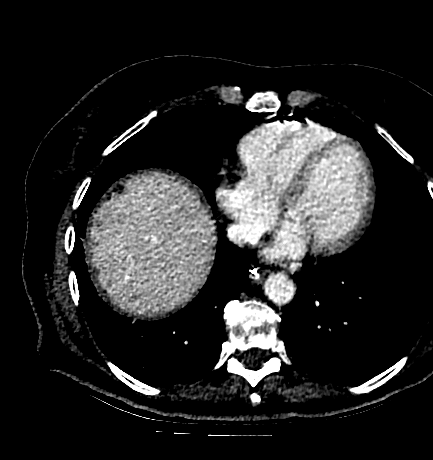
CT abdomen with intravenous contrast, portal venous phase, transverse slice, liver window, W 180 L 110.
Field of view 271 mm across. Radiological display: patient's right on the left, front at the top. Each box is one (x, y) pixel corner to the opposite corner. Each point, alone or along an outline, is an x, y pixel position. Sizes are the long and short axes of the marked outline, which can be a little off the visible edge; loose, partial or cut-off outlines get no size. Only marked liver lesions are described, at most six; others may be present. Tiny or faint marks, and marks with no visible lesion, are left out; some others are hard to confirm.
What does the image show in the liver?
Hypoattenuating focal lesion in the right liver lobe.
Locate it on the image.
Location on the image: (120, 189).